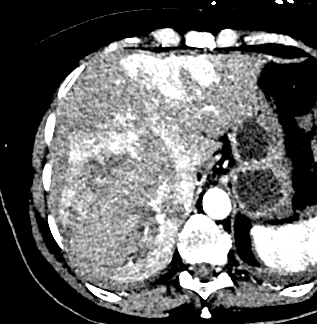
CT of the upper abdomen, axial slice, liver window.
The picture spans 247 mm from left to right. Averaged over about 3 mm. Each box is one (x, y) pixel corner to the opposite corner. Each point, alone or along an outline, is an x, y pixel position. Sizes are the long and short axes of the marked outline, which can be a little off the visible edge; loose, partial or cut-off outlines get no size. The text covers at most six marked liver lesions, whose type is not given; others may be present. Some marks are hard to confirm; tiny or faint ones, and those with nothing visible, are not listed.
On this image: At least two marked liver lesions are seen on this slice. (1) Large faintly hypoattenuating lesion, mainly in the right lobe, at (115, 228). (2) 14 x 8 mm lesion in the left lobe, outline 182,70 185,70 188,73 191,80 191,84 187,87 184,85 180,77 180,72. Lesion 1 is hypoattenuating to the liver parenchyma by about 15 HU (70 versus 85 HU). Its attenuation is heterogeneous, from about 40 to 100 HU.
IMPRESSION: Multiple liver lesions in both lobes.